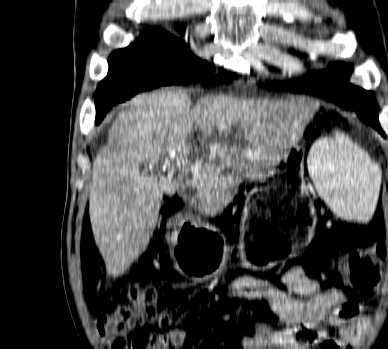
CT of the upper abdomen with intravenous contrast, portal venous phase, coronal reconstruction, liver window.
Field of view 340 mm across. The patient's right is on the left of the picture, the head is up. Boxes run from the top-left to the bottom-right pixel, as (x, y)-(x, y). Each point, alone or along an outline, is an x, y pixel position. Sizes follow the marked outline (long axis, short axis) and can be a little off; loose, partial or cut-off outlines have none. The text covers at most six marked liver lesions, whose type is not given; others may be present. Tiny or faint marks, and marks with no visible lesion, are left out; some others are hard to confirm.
On this image: This plane shows three marked areas, which belong to two liver lesions. (1a) Large hypoattenuating part in the left liver lobe, at (226, 150). (1b) Poorly enhancing, hypoattenuating part, mainly in the left lobe, at (188, 192). (2) Hypoattenuating lesion in the liver, at (147, 167). Part 1a measures about 50 HU against about 80 HU in the liver around it. It is partially enhancing, ranging from about 25 to 85 HU.
Impression: Multiple liver lesions. All are hypoattenuating to the liver.